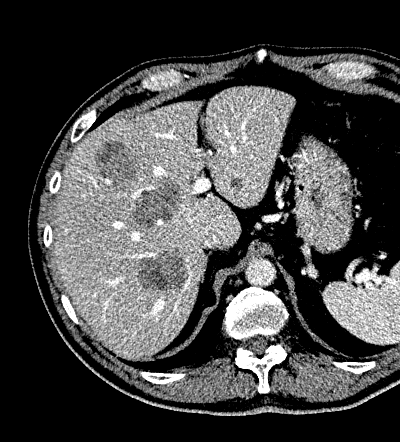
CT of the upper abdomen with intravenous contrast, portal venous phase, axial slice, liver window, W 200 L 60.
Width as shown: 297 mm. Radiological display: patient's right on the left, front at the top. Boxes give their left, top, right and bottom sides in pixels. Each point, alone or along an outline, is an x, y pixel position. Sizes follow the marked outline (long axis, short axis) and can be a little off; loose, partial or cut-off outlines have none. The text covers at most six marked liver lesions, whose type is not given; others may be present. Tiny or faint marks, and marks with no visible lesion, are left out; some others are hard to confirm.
Findings: Four focal liver lesions are marked on this slice. (1) Hypoattenuating, poorly enhancing mass lesion, 43 by 29 mm, mostly in the right hepatic lobe, outline (164, 178) (172, 180) (179, 186) (181, 193) (179, 205) (173, 211) (171, 217) (168, 220) (158, 221) (149, 228) (141, 227) (135, 222) (132, 216) (135, 201) (143, 191) (155, 189) (159, 181). (2) Poorly enhancing, hypoattenuating mass, 38 by 33 mm, in the right hepatic lobe, outline (175, 249) (178, 250) (182, 256) (187, 273) (187, 277) (183, 285) (179, 288) (169, 288) (165, 290) (144, 287) (138, 278) (140, 261) (145, 258) (154, 258) (162, 253) (171, 252). (3) Poorly enhancing, hypoattenuating mass lesion, 37 by 28 mm, in the right hepatic lobe, anteriorly, outline (108, 142) (122, 143) (129, 150) (136, 162) (137, 170) (135, 178) (122, 189) (115, 189) (111, 186) (108, 181) (100, 174) (100, 170) (96, 162) (95, 156) (97, 151). (4) 9 mm hypoattenuating focal lesion in the left liver lobe, outline (233, 178) (239, 178) (241, 180) (240, 187) (236, 188) (231, 186) (231, 181). Lesion 1 is hypoattenuating to the liver parenchyma by about 35 HU (55 versus 90 HU).
Conclusion: Four liver lesions in both lobes, the largest 4.3 cm on this slice. All are hypoattenuating to the liver.